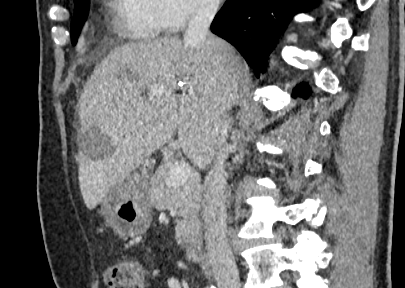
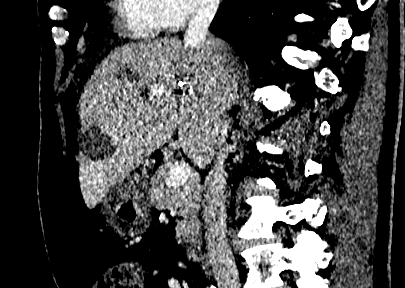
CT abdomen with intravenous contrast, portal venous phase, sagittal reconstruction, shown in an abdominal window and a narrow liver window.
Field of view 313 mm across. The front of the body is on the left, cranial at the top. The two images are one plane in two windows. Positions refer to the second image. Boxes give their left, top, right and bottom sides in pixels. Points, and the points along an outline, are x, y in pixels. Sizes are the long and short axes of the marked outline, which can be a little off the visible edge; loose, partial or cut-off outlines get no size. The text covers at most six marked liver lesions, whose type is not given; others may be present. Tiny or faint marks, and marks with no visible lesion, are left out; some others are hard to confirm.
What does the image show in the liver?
Two focal liver lesions are marked on this plane. (1) Hypoattenuating, poorly enhancing lesion in the left lobe, abutting the liver capsule, at (94, 144). This plane passes near its edge. (2) Ovoid poorly enhancing, hypoattenuating lesion, 1.8 x 1.2 cm, in the left hepatic lobe, within left=116, top=65, right=138, bottom=80.
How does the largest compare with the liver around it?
Lesion 1 measures about 50 HU against about 100 HU in the liver around it.